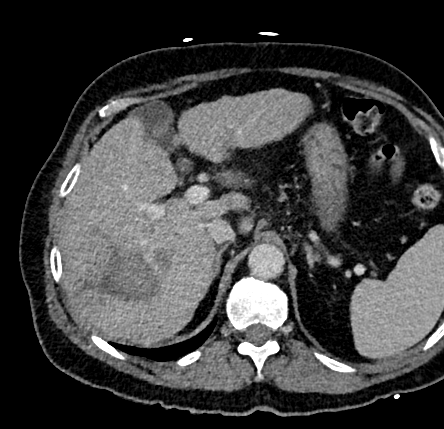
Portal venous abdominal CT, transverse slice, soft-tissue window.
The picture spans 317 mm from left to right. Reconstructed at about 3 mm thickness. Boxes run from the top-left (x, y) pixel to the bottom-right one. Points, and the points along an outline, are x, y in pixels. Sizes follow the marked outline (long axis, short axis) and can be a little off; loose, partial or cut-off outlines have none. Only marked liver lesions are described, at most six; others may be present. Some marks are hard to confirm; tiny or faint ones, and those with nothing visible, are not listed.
A large hypoattenuating lesion is seen in the right liver lobe. It is hypoattenuating to the liver parenchyma by about 35 HU (50 versus 85 HU). It enhances only in part, measuring from about 20 to 85 HU. Position: (131, 275).